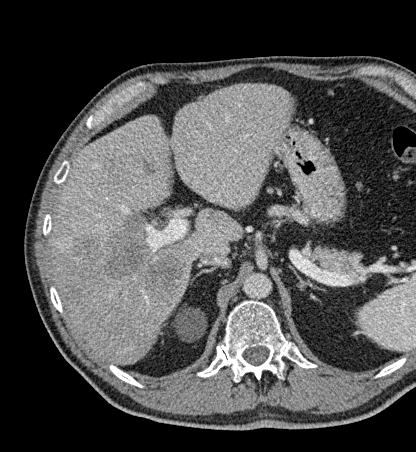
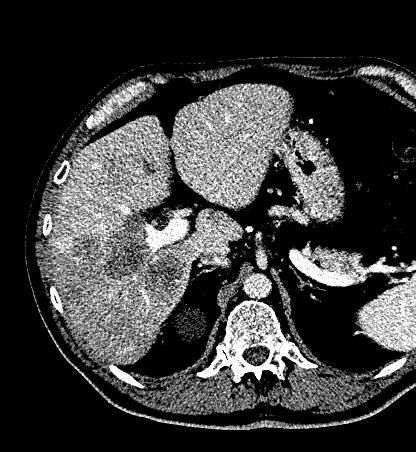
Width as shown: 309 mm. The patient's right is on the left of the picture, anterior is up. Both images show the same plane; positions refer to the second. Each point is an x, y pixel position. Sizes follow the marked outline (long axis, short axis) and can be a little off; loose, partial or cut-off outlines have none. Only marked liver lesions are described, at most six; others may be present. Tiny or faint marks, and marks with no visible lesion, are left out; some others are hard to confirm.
CT abdomen, portal venous phase, transverse slice, shown in an abdominal window and a narrow liver window.
FINDINGS: This slice shows two marked areas that join into one lesion outside it. (1a) Hypoattenuating, poorly enhancing part mostly in the right hepatic lobe, 6.5 x 3.7 cm overall, at (129, 254). (1b) 1.8 x 1.5 cm hypoattenuating part in the right liver lobe, at (86, 246). Part 1a's attenuation is about 55 HU; the adjacent liver is about 85 HU. It could be a cluster of lesions or two adjacent lesions that have merged.